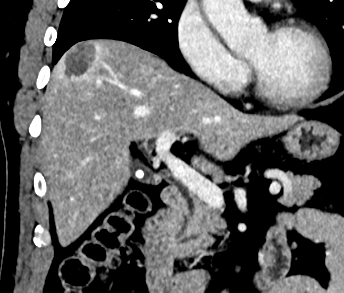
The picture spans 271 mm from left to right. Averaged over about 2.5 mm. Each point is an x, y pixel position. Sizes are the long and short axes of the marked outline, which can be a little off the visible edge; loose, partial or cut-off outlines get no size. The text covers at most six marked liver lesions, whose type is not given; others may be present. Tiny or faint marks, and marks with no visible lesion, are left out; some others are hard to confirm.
Liver CT, portal venous phase, coronal reconstruction, liver window.
Description: Oval poorly enhancing, hypoattenuating mass in the right liver lobe, abutting the liver capsule, about 3.2 x 2.1 cm. It measures about 50 HU against about 100 HU in the liver around it.
Impression: Oval poorly enhancing, hypoattenuating mass in the right liver lobe, 3.2 cm on this plane.